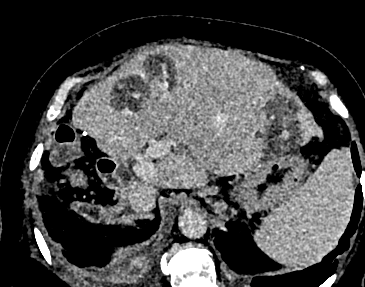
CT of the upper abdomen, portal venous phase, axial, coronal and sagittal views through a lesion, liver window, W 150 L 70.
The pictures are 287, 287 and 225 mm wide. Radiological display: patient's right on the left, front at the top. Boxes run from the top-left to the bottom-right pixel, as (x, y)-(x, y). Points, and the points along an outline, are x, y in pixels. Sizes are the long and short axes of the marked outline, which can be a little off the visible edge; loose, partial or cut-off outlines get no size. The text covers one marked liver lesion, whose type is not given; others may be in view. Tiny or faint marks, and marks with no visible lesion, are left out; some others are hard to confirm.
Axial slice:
There is a round hypoattenuating, poorly enhancing lesion in the liver, measuring about 34 by 30 mm. It is hypoattenuating to the liver parenchyma by about 35 HU (45 versus 80 HU). Its edge follows (129, 76) (141, 77) (147, 82) (149, 87) (149, 93) (144, 99) (141, 108) (135, 112) (127, 109) (117, 109) (111, 104) (110, 101) (110, 94) (115, 83) (119, 79).
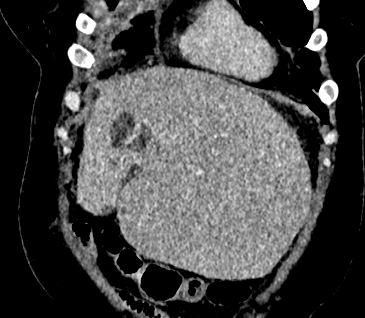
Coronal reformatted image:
32 by 30 mm. Its edge follows (124, 112) (131, 113) (149, 131) (149, 138) (146, 141) (144, 147) (137, 149) (136, 151) (132, 151) (131, 149) (127, 148) (114, 147) (112, 144) (110, 129) (111, 125) (113, 121) (121, 113).
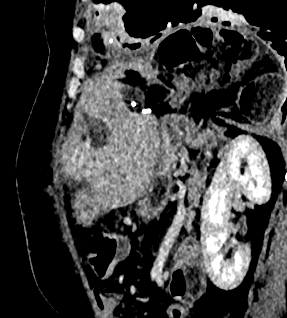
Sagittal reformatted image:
31 by 20 mm. Its outline runs through (82, 113) (87, 113) (88, 115) (99, 118) (104, 122) (109, 131) (106, 144) (102, 145) (101, 147) (94, 148) (91, 147) (89, 140) (83, 137) (78, 125) (78, 120).
Impression: The lesion is 3.2 x 2.9 x 3.1 cm in extent (transverse x anteroposterior x craniocaudal), about 14 mL.